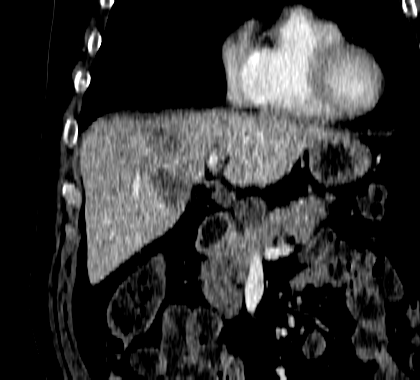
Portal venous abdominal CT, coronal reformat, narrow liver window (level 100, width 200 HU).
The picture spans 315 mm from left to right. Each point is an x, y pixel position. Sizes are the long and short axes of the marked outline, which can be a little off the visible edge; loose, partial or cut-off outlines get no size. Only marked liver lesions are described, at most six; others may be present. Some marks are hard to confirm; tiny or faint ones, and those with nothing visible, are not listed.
- Findings: Large lobulated hypoattenuating lesion in the liver.
- Appearance: It measures about 80 HU against about 110 HU in the liver around it. It shows heterogeneous contrast enhancement, from about 50 to 110 HU. It could be a cluster of lesions or two adjacent lesions that have merged.
- Position: (171, 175).
- Impression: Large lobulated hypoattenuating lesion in the liver.